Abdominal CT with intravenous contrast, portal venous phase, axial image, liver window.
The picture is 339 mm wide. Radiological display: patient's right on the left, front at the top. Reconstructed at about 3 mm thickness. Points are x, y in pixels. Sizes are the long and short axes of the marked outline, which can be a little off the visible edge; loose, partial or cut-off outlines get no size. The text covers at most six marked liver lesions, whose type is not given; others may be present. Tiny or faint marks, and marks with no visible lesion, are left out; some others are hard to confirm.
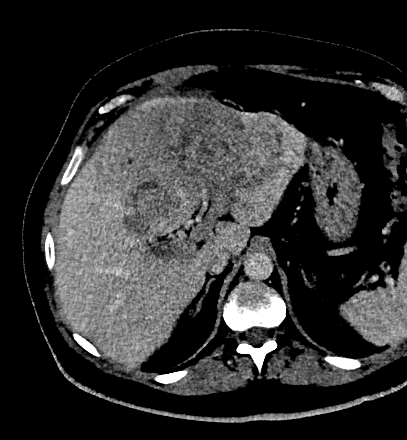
FINDINGS: A large lobulated hypoattenuating mass is seen in the liver. It measures about 70 HU against about 95 HU in the liver around it. It could be a cluster of lesions or two adjacent lesions that have merged. Position: (161, 154).
Conclusion: Large lobulated hypoattenuating mass in the liver.